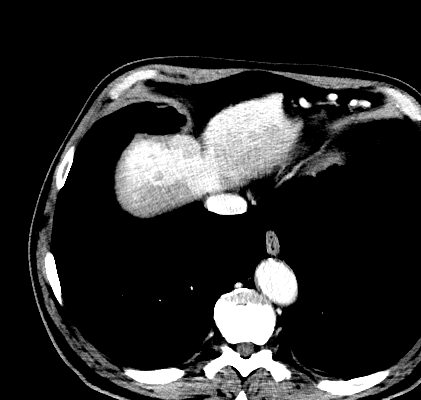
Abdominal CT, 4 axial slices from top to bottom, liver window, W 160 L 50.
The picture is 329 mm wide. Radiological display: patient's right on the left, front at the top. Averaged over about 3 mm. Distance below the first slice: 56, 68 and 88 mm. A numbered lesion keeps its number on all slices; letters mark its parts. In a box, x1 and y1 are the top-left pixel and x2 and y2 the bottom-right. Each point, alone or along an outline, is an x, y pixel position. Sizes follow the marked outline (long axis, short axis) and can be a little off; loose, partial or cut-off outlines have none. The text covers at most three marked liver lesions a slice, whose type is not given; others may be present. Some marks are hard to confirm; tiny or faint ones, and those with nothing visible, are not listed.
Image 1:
(1) A lesion is seen in the liver; it measures about 9 mm on this slice. It is too small to characterize. Location on the image: x1=153 y1=172 x2=163 y2=182.
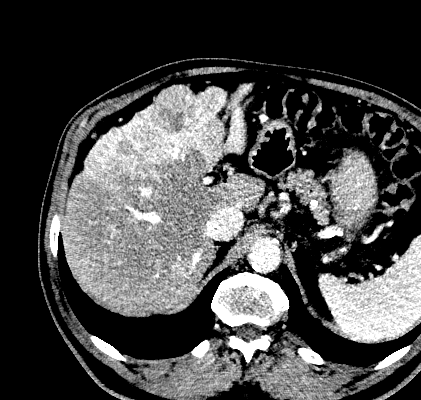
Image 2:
This slice shows at least two marked areas that join into one lesion outside it. (2a) Large part in the liver, at (173, 109). (2b) Part, in the left liver lobe, at (214, 130). Part 2a's outline is notched, as when neighboring lesions touch.
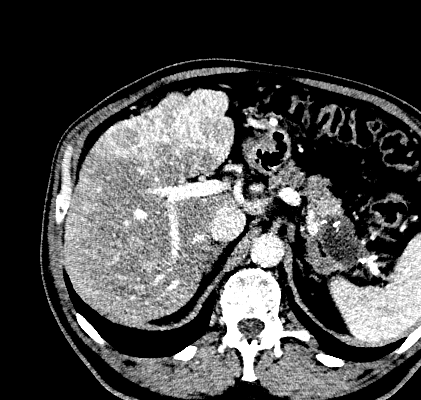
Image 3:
This slice shows three marked areas that join into one lesion outside it. (2a) Large part mostly in the right hepatic lobe, at (105, 166). (2b) Part, in the liver, abutting the liver capsule, at (175, 101). (2c) Part, in the left liver lobe, at (215, 130).
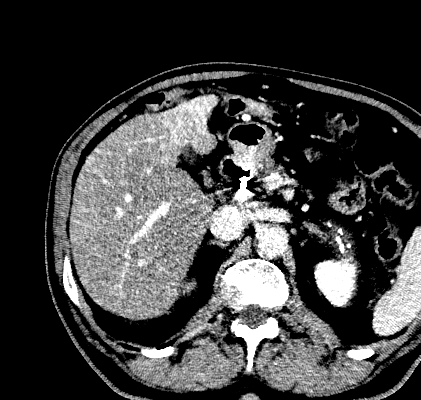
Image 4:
(2) This slice shows a focal lesion in the liver. This slice passes near its lower end. Location on the image: (188, 129).
Impression: Marked liver lesions in both lobes, with areas that join one another between slices.